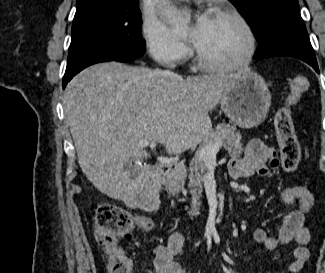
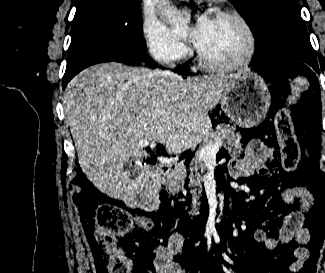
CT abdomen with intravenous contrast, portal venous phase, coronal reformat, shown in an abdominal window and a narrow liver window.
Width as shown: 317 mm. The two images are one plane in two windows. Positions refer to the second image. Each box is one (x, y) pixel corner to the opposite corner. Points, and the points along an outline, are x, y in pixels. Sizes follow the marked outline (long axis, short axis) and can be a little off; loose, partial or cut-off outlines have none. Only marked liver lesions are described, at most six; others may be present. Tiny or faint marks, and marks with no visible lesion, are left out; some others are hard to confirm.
{"findings": "This plane shows two marked liver lesions. (1) Slightly hypoattenuating lesion, in the liver, subcapsular, at (145, 196). (2) 19 by 15 mm poorly enhancing, hypoattenuating lesion in the right hepatic lobe, within (123, 160) to (140, 178).", "appearance": "Lesion 1 measures about 65 HU against about 75 HU in the liver around it.", "impression": "Multiple liver lesions."}